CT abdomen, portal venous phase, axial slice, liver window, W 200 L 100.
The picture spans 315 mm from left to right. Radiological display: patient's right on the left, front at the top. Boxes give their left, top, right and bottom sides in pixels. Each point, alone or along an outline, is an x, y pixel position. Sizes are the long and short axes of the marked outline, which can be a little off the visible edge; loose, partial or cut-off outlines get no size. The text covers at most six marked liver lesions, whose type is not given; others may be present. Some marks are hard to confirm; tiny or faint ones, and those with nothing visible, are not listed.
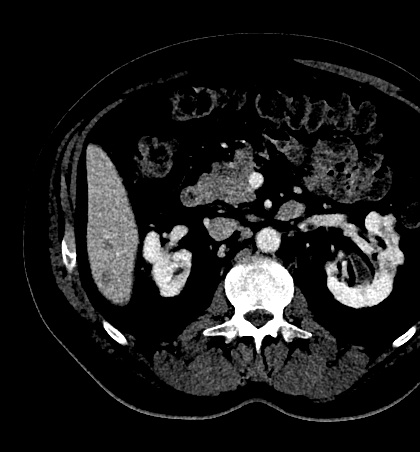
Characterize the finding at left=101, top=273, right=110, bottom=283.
Hypoattenuating lesion in the right hepatic lobe, about 9 mm.
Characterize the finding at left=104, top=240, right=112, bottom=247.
Hypoattenuating lesion in the right lobe, about 7 mm.